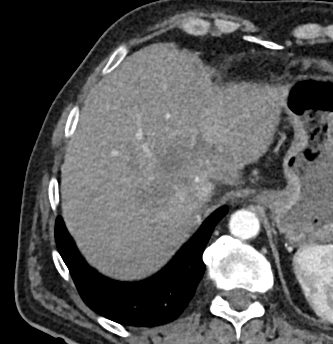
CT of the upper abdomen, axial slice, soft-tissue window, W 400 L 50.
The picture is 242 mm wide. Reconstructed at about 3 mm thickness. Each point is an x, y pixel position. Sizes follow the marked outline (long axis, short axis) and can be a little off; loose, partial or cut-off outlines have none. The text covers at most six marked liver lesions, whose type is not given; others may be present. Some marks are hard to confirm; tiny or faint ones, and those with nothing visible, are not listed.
FINDINGS: This slice shows a large hypoattenuating mass lesion in the liver. Its attenuation is about 45 HU; the adjacent liver is about 75 HU. It could be a cluster of lesions or two adjacent lesions that have merged. It lies at (174, 158).
Impression: Large hypoattenuating mass lesion in the liver on this slice.